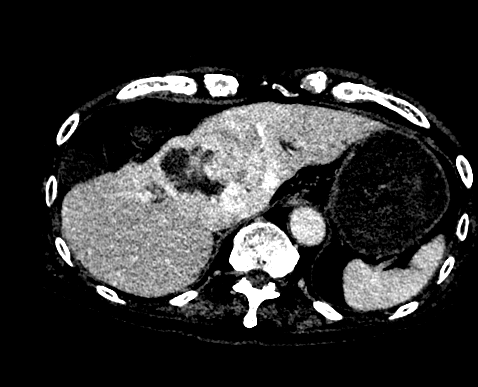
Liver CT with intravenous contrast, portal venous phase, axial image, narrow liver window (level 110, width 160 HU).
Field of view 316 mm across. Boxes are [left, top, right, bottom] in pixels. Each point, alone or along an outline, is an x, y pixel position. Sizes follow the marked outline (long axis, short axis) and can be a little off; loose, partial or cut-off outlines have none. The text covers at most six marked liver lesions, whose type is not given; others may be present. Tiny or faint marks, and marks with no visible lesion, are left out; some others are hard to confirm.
On this image: There is a mass lesion with heterogeneous enhancement in the liver, measuring about 74 x 65 mm. Its values run from about 40 to 180 HU. Its edge follows 229,118 243,118 254,123 262,131 267,143 267,156 264,166 269,174 268,192 256,207 241,215 222,214 211,206 207,198 196,191 177,190 161,167 161,161 167,151 172,148 191,149 195,147 201,133 209,125.
IMPRESSION: Mass lesion with heterogeneous enhancement in the liver, 7.4 cm on this slice.